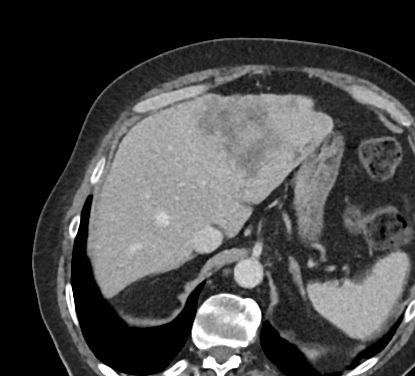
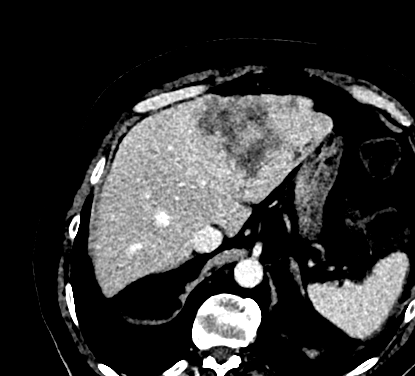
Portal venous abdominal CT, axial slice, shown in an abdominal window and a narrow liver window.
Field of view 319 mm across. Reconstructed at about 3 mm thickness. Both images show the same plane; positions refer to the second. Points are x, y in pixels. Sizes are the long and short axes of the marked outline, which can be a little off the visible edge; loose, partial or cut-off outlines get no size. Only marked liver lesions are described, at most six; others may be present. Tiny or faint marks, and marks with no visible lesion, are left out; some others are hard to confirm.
On this image: One marked liver lesion appears as two separate parts on this slice. (1a) 7.0 x 5.2 cm hypoattenuating part in the left lobe, at (241, 127). (1b) 1.2 x 1.0 cm hypoattenuating part in the left hepatic lobe, abutting the liver capsule, at (293, 103). Part 1a is hypoattenuating to the liver parenchyma by about 40 HU (60 versus 100 HU).